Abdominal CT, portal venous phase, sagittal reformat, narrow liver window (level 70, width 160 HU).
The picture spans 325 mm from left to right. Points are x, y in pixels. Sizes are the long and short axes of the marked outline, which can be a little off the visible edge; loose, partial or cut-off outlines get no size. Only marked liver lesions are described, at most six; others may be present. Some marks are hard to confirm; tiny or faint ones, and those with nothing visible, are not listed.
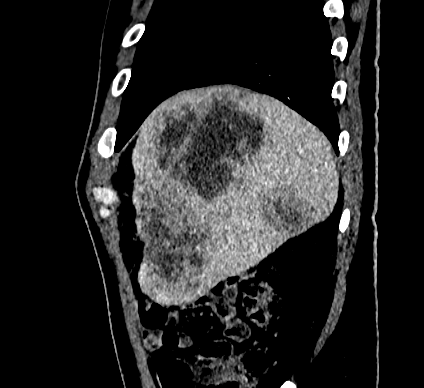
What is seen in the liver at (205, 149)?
Large hypoattenuating mass in the right hepatic lobe. It is hypoattenuating to the liver parenchyma by about 55 HU (30 versus 85 HU). It is partially enhancing, ranging from about 10 to 70 HU.
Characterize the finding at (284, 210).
Hypoattenuating mass lesion in the right liver lobe, posteriorly, about 4.1 x 3.4 cm. Its attenuation is about 60 HU; the adjacent liver is about 85 HU.
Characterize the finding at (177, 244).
Large hypoattenuating lesion in the right hepatic lobe. It is hypoattenuating to the liver parenchyma by about 30 HU (55 versus 85 HU). It is partially enhancing, ranging from about 25 to 85 HU.